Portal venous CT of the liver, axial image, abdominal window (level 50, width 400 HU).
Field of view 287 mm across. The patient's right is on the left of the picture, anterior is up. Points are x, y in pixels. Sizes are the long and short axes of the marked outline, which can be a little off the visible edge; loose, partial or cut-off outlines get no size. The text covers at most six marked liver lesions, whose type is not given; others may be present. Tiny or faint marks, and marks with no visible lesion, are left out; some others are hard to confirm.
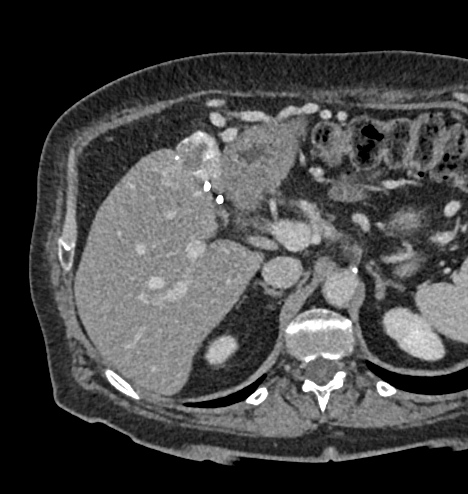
This slice shows a heterogeneous lesion in the liver, abutting the liver capsule. It is heterogeneous, ranging from about 35 to 165 HU. Position: (196, 153).